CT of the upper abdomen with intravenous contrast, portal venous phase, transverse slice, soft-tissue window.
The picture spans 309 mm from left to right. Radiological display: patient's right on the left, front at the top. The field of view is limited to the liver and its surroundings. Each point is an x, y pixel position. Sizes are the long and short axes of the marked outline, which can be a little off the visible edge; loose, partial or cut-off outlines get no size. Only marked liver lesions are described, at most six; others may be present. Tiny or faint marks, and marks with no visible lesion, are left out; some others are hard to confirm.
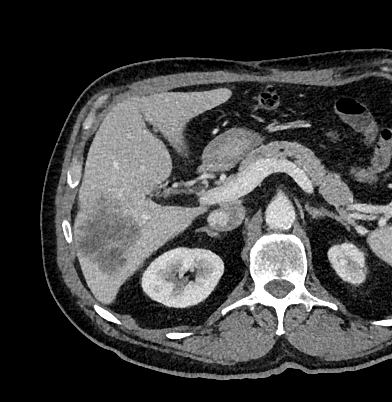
FINDINGS: A hypoattenuating, poorly enhancing lesion is seen in the right lobe; it measures about 63 by 51 mm on this slice. It is hypoattenuating to the liver parenchyma by about 55 HU (55 versus 110 HU).
Impression: Hypoattenuating, poorly enhancing lesion, 6.3 cm, in the right lobe.